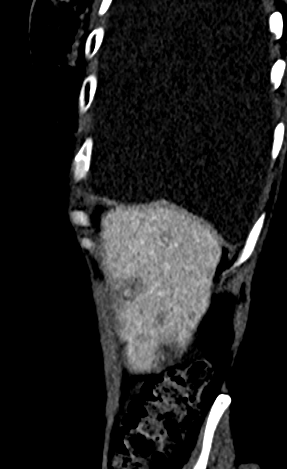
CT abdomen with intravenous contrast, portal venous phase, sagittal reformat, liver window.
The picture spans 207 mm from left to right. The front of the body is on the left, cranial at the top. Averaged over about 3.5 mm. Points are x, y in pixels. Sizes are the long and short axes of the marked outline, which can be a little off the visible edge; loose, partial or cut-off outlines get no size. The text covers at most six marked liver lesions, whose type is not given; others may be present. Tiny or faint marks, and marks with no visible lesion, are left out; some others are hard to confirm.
On this image: This plane shows at least three marked liver lesions. (1) 22 by 15 mm ovoid hypoattenuating lesion in the right liver lobe, at (129, 289). (2) Hypoattenuating, poorly enhancing focal lesion, in the right hepatic lobe, at (165, 350). (3) Hypoattenuating lesion, 9 by 6 mm, in the right liver lobe, at (160, 318). Lesion 1's attenuation is about 75 HU; the adjacent liver is about 100 HU.
Summary: Multiple liver lesions in the right lobe. All are hypoattenuating to the liver.